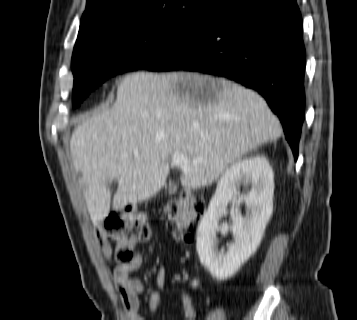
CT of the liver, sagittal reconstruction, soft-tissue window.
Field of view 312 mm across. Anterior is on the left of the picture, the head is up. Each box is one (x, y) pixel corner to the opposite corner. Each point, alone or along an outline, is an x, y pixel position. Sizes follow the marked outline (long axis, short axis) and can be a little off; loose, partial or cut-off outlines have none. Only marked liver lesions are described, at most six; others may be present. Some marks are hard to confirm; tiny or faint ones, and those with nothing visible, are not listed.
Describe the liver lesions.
This plane shows two marked liver lesions. (1) Ovoid hypoattenuating lesion, 4.6 x 3.3 cm, in the right hepatic lobe, outline 179,71 196,71 197,74 210,74 211,77 218,77 222,83 222,93 219,102 217,102 216,105 212,105 211,108 188,108 184,102 180,102 171,88 171,80 174,79. (2) 0.6 cm hypoattenuating focal lesion in the liver, outline 77,171 81,171 82,176 77,176. At this size, lesion 2 is too small to characterize.
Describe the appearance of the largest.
Lesion 1 measures about 45 HU against about 105 HU in the liver around it.